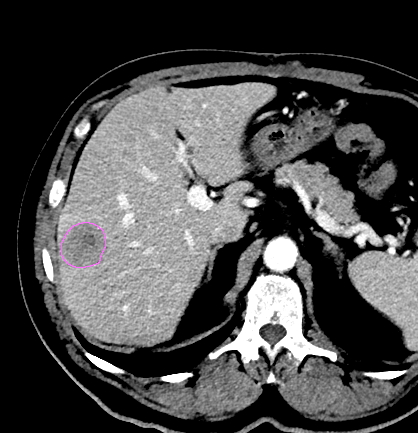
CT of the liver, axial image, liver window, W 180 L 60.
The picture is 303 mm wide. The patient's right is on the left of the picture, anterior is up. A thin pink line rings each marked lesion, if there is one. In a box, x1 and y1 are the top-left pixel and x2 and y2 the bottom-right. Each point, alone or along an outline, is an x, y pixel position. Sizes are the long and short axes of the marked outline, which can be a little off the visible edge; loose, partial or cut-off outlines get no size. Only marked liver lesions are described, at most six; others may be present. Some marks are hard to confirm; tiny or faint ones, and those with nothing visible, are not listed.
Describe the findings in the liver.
There is a hypoattenuating mass in the right lobe, measuring about 34 by 31 mm.
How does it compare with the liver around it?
Its attenuation is about 70 HU; the adjacent liver is about 90 HU.